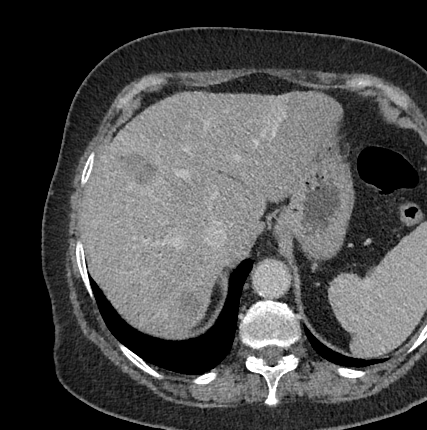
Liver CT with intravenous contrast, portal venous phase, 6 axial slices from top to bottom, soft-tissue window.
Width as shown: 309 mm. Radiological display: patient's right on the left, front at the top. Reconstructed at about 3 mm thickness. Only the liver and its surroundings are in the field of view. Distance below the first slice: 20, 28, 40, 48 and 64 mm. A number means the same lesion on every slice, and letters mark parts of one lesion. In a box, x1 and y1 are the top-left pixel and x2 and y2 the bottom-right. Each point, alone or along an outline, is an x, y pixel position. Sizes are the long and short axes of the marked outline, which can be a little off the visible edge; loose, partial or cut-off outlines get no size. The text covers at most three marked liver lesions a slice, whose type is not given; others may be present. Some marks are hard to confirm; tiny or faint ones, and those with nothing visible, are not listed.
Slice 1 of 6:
This slice shows two marked liver lesions. (1) Ovoid hypoattenuating, poorly enhancing lesion, 3.0 x 1.9 cm, mostly in the right hepatic lobe, within x1=119 y1=153 x2=157 y2=183. (2) Round hypoattenuating lesion, 2.0 x 1.7 cm, in the right lobe, toward the back, within x1=176 y1=291 x2=202 y2=314. Lesion 1's attenuation is about 50 HU; the adjacent liver is about 85 HU.
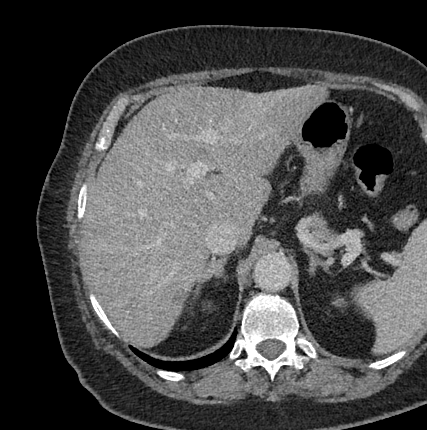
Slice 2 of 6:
(2) There is a hypoattenuating lesion in the right liver lobe, posteriorly. It is larger on the slices above. It lies at (178, 297).
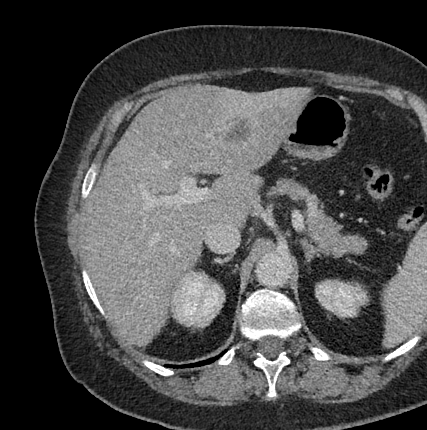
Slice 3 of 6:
(3) There is a round hypoattenuating, poorly enhancing lesion in the left hepatic lobe, measuring about 2.2 x 1.8 cm. Its attenuation is about 35 HU; the adjacent liver is about 80 HU. Its bounding box is x1=224 y1=118 x2=250 y2=142.
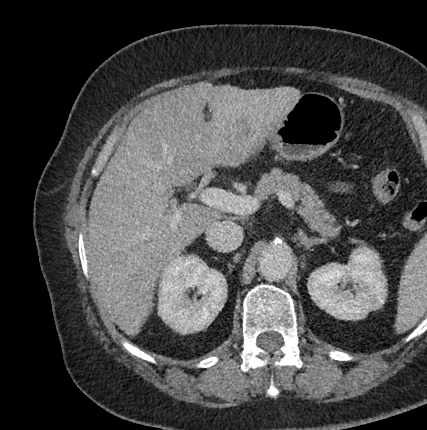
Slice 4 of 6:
(3) There is a hypoattenuating lesion in the left lobe. It measures about 65 HU against about 85 HU in the liver around it. It lies at (238, 129).
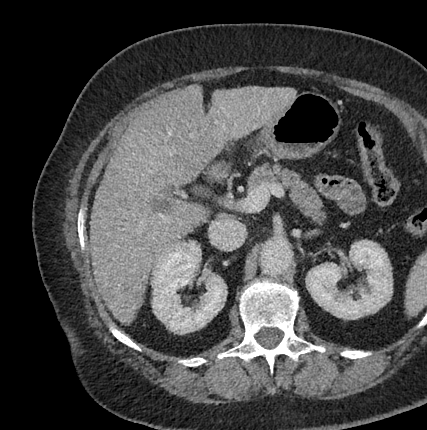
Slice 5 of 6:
(4) There is a poorly enhancing, hypoattenuating lesion in the right lobe, measuring about 1.8 x 1.2 cm. It measures about 35 HU against about 80 HU in the liver around it. Its bounding box is x1=150 y1=196 x2=173 y2=213.
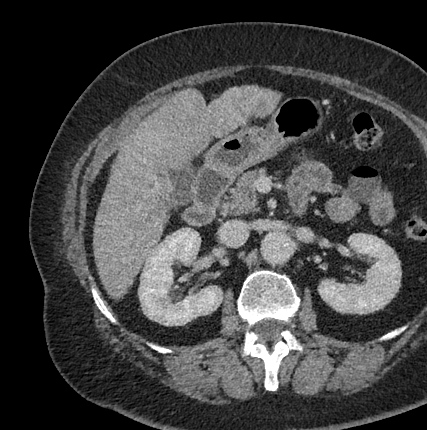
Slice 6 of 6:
(4) There is a hypoattenuating focal lesion in the right hepatic lobe. It is larger on the slices above. It measures about 50 HU against about 70 HU in the liver around it. Location on the image: (160, 207).
IMPRESSION: Four marked liver lesions are seen on these slices in both lobes. The largest has a longest axial diameter of 30 mm over all slices, spans 26 mm from top to bottom and holds about 7.4 mL.